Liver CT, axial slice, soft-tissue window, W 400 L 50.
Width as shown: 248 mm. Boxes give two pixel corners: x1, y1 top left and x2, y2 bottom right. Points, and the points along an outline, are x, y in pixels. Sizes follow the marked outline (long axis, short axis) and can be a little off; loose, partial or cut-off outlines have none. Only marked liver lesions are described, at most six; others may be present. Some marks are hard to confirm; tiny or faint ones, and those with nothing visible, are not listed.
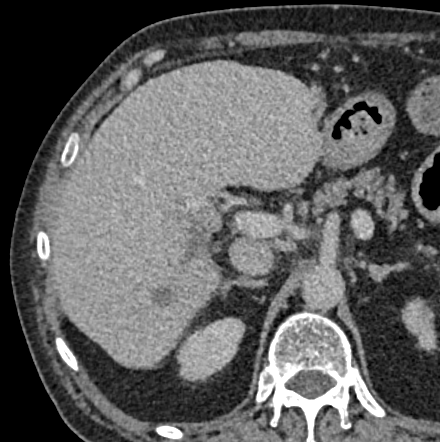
Findings: This slice shows two marked liver lesions. (1) Lobulated hypoattenuating mass, mainly in the right lobe, at (194, 251). This slice passes near its lower end. (2) Rounded hypoattenuating lesion, 13 x 12 mm, in the right liver lobe, toward the back, within x1=152 y1=286 x2=174 y2=306. Lesion 1 measures about 50 HU against about 90 HU in the liver around it. Its attenuation is heterogeneous, from about 20 to 95 HU. It could be a cluster of lesions or two adjacent lesions that have merged.
IMPRESSION: Multiple liver lesions in the right lobe.